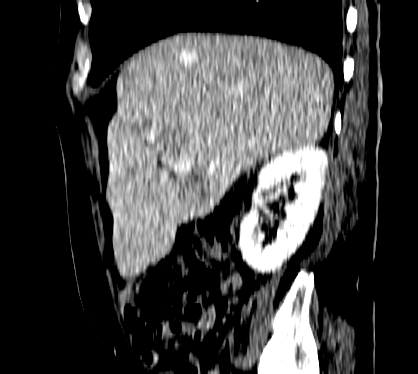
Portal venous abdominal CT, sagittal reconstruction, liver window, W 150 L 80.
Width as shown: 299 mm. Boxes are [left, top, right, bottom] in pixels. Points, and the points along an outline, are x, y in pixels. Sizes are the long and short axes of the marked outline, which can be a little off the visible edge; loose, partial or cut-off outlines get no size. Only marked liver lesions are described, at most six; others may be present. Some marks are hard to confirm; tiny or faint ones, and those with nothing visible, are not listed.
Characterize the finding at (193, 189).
Round hypoattenuating focal lesion in the liver, about 28 x 25 mm. Its attenuation is about 85 HU; the adjacent liver is about 105 HU.
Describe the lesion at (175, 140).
Hypoattenuating focal lesion in the liver, about 24 x 19 mm. It is hypoattenuating to the liver parenchyma by about 25 HU (85 versus 110 HU).